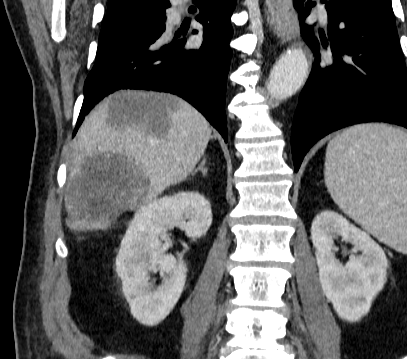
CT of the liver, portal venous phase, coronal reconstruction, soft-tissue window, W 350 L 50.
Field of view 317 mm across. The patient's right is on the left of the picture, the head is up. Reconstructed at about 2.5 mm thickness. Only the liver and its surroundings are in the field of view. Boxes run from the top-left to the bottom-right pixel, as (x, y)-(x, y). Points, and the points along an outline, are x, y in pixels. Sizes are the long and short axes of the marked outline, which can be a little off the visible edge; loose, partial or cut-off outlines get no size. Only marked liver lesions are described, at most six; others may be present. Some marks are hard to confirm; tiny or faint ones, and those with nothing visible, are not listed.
- Findings: This plane shows two marked areas that join into one lesion outside it. (1a) Hypoattenuating part, 70 by 53 mm, in the right hepatic lobe, abutting the liver capsule, within (65, 151)-(149, 224). (1b) Hypoattenuating, poorly enhancing part, in the right hepatic lobe, subcapsular, at (149, 112).
- Appearance: Part 1a's attenuation is about 30 HU; the adjacent liver is about 95 HU.